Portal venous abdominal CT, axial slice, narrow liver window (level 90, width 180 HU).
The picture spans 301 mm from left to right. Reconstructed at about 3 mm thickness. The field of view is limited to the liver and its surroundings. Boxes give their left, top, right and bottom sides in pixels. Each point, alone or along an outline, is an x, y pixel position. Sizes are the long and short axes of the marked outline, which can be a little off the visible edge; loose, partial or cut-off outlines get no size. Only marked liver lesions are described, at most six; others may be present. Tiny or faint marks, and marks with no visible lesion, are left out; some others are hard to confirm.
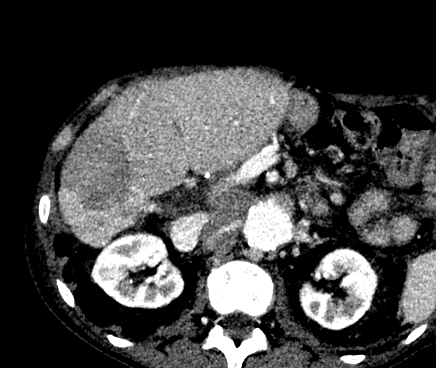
Description: Hypoattenuating lesion in the right liver lobe, about 58 x 47 mm. It is hypoattenuating to the liver parenchyma by about 20 HU (90 versus 110 HU). It lies within left=63, top=127, right=130, bottom=208.
IMPRESSION: Hypoattenuating lesion in the right liver lobe, up to 5.8 cm here.